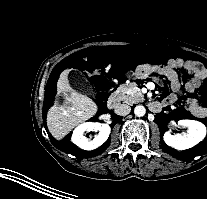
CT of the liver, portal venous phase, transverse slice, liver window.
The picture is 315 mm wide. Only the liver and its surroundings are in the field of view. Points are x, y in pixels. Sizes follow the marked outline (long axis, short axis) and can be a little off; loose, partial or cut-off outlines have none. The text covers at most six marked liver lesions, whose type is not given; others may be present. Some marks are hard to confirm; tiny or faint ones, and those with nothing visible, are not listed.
There is a lobulated poorly enhancing, hypoattenuating lesion in the right liver lobe. It measures about 55 HU against about 110 HU in the liver around it. It may consist of adjoining lesions. Position: (60, 100).